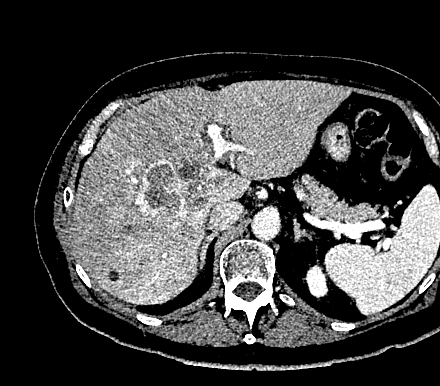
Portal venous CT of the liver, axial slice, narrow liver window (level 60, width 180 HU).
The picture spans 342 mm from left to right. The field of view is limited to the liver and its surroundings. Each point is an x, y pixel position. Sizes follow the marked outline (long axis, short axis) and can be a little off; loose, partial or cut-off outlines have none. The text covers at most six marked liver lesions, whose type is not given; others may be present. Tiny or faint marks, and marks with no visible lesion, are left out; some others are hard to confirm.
This slice shows four marked areas, which belong to two liver lesions. (1a) Hypoattenuating part in the liver, at (167, 189). This slice passes near its lower end. (1b) Hypoattenuating part, in the right lobe, at (185, 230). It is larger on the slices above. (2) Hypoattenuating lesion, 8 mm, in the right liver lobe, toward the back, at (113, 274). (1c) Hypoattenuating part in the liver, at (218, 180). This slice passes near its lower end. Lesion 2 is too small to characterize. Part 1a is hypoattenuating to the liver parenchyma by about 25 HU (60 versus 85 HU). It enhances only in part, measuring from about 30 to 110 HU.